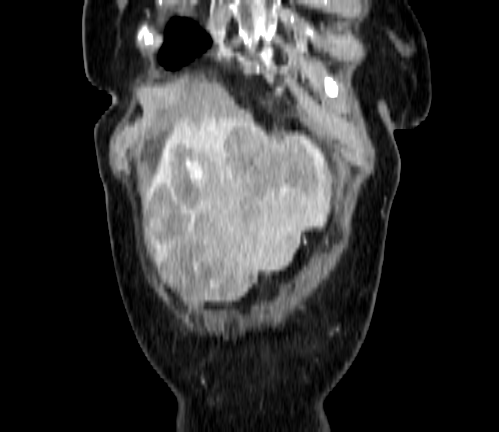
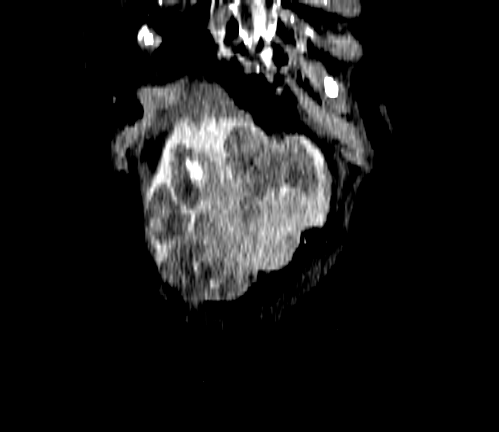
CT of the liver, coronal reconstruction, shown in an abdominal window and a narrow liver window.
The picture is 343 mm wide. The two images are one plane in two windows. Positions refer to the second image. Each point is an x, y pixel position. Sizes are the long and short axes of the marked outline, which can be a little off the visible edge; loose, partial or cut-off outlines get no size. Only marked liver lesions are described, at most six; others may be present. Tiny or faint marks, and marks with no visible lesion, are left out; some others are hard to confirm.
Description: This plane shows at least two marked areas that join into one lesion outside it. (1a) Large hypoattenuating part, mostly in the left hepatic lobe, at (197, 266). (1b) Hypoattenuating part, 7.2 x 6.5 cm overall, in the left lobe, at (288, 165). Part 1a is hypoattenuating to the liver parenchyma by about 35 HU (90 versus 125 HU). Its attenuation is heterogeneous, from about 60 to 145 HU. It could be a cluster of lesions or two adjacent lesions that have merged.